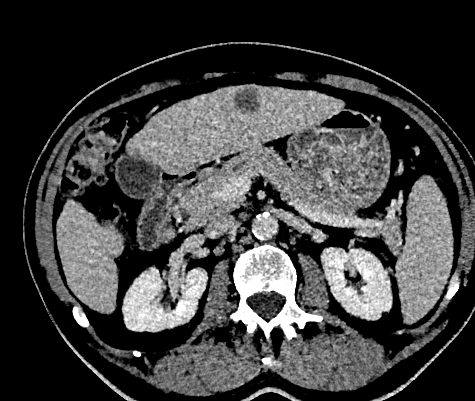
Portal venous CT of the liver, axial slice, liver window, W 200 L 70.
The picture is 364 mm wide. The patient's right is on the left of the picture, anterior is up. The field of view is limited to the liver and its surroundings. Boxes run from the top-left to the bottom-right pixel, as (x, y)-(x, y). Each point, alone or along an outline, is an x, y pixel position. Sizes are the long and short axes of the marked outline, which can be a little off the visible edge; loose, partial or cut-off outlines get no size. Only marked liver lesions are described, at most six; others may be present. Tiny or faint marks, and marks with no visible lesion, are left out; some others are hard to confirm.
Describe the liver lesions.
There is a rounded poorly enhancing, hypoattenuating focal lesion in the left lobe, measuring about 2.1 x 2.1 cm.
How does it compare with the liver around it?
It measures about 40 HU against about 90 HU in the liver around it.
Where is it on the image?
Its edge follows (246, 87) (254, 88) (257, 91) (259, 105) (257, 110) (253, 112) (242, 112) (237, 109) (234, 104) (234, 97) (237, 91).